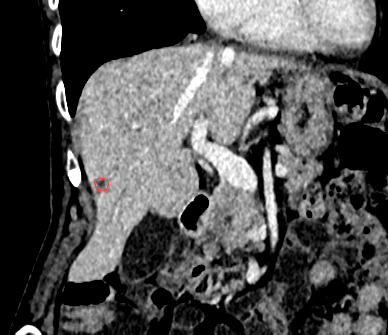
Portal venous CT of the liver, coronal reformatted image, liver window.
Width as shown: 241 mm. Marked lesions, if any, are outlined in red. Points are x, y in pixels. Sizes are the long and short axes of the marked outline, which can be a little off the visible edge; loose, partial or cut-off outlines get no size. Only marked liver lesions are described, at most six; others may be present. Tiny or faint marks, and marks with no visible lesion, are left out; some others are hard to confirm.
A hypoattenuating focal lesion is seen in the right hepatic lobe; it measures about 8 mm on this plane. It is too small to characterize.